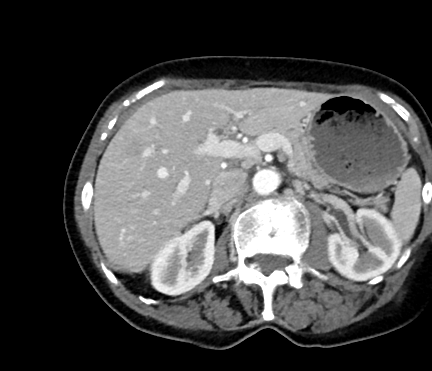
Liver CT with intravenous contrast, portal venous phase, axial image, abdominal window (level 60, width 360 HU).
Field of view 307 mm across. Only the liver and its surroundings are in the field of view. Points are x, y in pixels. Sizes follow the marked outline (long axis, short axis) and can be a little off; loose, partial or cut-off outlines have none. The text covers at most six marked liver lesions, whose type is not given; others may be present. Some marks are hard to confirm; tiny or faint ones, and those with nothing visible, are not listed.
On this image: Hypoattenuating lesion in the right liver lobe. This slice passes near its upper end. It measures about 105 HU against about 125 HU in the liver around it. Location on the image: (135, 147).
Impression: Hypoattenuating lesion in the right liver lobe.